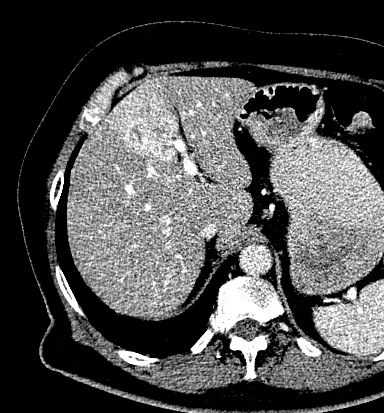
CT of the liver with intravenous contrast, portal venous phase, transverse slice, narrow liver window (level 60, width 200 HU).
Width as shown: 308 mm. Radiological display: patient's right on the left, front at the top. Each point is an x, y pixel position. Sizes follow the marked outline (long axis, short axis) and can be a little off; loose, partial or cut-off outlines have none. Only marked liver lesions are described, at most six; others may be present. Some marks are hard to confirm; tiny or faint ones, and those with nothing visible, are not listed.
FINDINGS: There is a faintly hyperattenuating lesion in the liver. Its attenuation is about 110 HU; the adjacent liver is about 95 HU. Position: (148, 135).
IMPRESSION: Faintly hyperattenuating lesion in the liver.